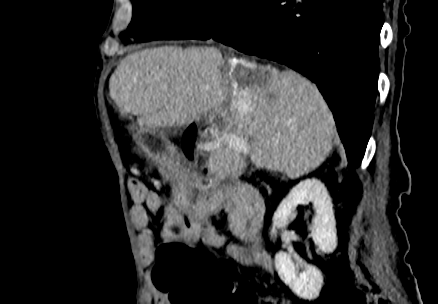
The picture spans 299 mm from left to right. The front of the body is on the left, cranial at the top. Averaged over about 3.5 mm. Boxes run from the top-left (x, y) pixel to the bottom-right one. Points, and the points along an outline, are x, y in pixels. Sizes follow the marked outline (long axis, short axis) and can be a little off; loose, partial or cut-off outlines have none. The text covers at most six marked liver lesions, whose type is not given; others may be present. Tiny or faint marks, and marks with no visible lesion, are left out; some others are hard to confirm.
CT of the liver, sagittal reconstruction, liver window, W 200 L 70.
{"findings": "A hypoattenuating focal lesion is seen in the right hepatic lobe; it measures about 2.6 x 1.5 cm on this plane.", "appearance": "It is hypoattenuating to the liver parenchyma by about 25 HU (50 versus 75 HU).", "position": "It lies within (232, 63) to (269, 87).", "impression": "Hypoattenuating focal lesion, 2.6 cm, in the right hepatic lobe."}